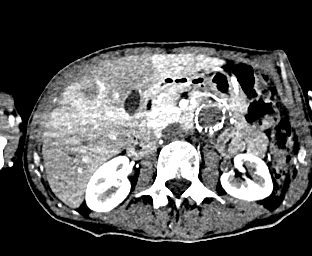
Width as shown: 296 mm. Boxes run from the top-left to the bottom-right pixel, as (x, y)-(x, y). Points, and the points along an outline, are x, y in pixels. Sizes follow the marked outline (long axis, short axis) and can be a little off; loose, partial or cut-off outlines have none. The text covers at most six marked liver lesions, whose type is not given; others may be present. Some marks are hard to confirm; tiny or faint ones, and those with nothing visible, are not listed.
CT of the liver, transverse slice, liver window.
FINDINGS: There is a rounded hypoattenuating focal lesion in the right liver lobe. This slice passes near its upper end. It is hypoattenuating to the liver parenchyma by about 35 HU (65 versus 100 HU). Location on the image: (91, 91).
Summary: Rounded hypoattenuating focal lesion in the right liver lobe.